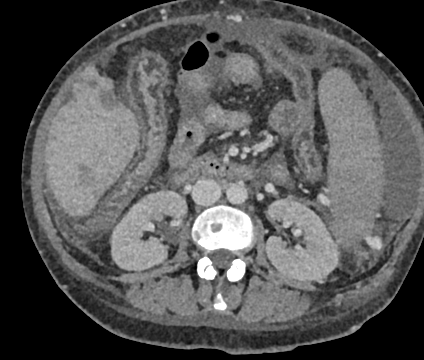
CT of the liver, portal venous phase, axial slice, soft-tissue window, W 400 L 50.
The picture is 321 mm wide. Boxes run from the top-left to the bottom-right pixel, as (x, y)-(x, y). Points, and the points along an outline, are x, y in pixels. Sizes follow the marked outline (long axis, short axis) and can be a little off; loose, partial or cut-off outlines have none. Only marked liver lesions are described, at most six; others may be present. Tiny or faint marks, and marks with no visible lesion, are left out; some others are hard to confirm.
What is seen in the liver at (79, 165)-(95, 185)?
Hypoattenuating lesion in the right lobe, about 18 by 13 mm. Its attenuation is about 65 HU; the adjacent liver is about 95 HU.
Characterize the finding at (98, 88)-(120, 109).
Ovoid poorly enhancing, hypoattenuating lesion in the right hepatic lobe, anteriorly, about 19 by 15 mm. It measures about 40 HU against about 90 HU in the liver around it.
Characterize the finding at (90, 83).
Hypoattenuating lesion in the right hepatic lobe, toward the front. Its attenuation is about 40 HU; the adjacent liver is about 85 HU.